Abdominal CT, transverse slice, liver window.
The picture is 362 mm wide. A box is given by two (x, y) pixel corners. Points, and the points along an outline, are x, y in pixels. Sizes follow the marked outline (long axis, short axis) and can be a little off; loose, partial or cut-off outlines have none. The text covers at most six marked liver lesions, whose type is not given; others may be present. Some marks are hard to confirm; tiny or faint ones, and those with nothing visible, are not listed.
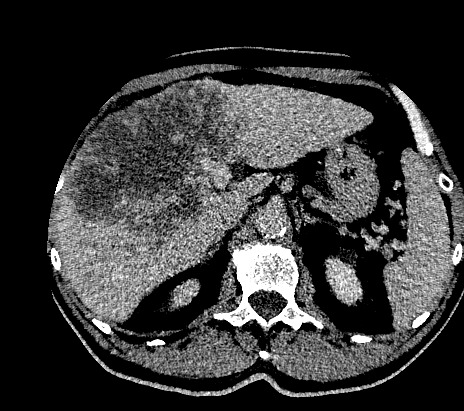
{"findings": "Hypoattenuating mass in the liver, about 151 by 103 mm.", "appearance": "It measures about 40 HU against about 75 HU in the liver around it.", "position": "Its bounding box is (66, 82)-(245, 242).", "impression": "Hypoattenuating mass in the liver, up to 15.1 cm here."}